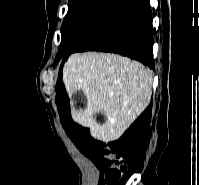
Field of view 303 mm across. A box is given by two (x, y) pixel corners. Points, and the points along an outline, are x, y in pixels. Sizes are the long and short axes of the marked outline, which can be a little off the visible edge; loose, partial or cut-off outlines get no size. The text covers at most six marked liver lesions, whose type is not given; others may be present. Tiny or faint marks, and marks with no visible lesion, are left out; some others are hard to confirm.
Abdominal CT, portal venous phase, sagittal reconstruction, narrow liver window (level 80, width 150 HU).
{"findings": "Two focal liver lesions are marked on this plane. (1) 3.1 x 2.3 cm ovoid hypoattenuating, poorly enhancing mass in the right lobe, outline (78, 89) (81, 89) (81, 90) (84, 93) (84, 95) (86, 97) (86, 105) (84, 108) (75, 108) (72, 103) (72, 95) (73, 93) (75, 91) (77, 91). (2) 2.2 x 1.9 cm poorly enhancing, hypoattenuating lesion in the right lobe, outline (98, 112) (102, 112) (106, 117) (106, 120) (103, 123) (103, 124) (99, 124) (99, 123) (97, 122) (93, 117) (94, 114).", "appearance": "Lesion 1 measures about 45 HU against about 110 HU in the liver around it.", "impression": "Multiple liver lesions in the right lobe, up to 3.1 cm here."}